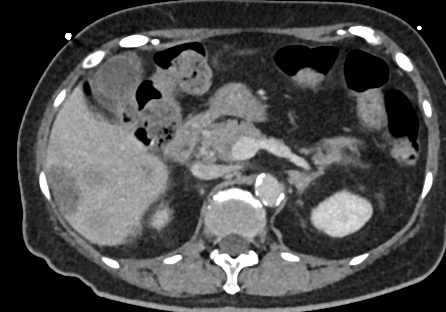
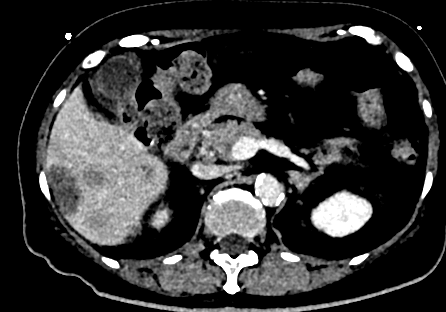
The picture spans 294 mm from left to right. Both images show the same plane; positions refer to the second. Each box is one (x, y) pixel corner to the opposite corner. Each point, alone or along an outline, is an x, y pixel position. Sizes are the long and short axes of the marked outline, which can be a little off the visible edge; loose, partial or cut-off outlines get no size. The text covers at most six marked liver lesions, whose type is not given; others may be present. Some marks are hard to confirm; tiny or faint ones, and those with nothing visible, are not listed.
CT abdomen with intravenous contrast, portal venous phase, axial slice, shown in an abdominal window and a narrow liver window.
{"findings": "This slice shows at least three marked areas, which belong to at least two liver lesions. (1a) Poorly enhancing, hypoattenuating part, 35 by 18 mm, in the right liver lobe, within (46, 164) to (80, 214). (1b) 16 by 12 mm hypoattenuating part in the right liver lobe, within (82, 168) to (104, 185). (2) Hypoattenuating focal lesion, 9 by 7 mm, in the right lobe, within (143, 166) to (153, 178).", "appearance": "Part 1a measures about 40 HU against about 95 HU in the liver around it.", "impression": "Multiple liver lesions in the right lobe, up to 3.5 cm here. All are hypoattenuating to the liver."}